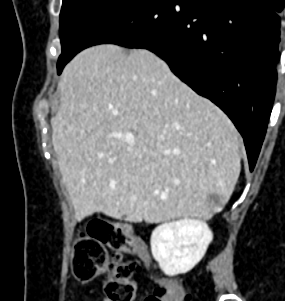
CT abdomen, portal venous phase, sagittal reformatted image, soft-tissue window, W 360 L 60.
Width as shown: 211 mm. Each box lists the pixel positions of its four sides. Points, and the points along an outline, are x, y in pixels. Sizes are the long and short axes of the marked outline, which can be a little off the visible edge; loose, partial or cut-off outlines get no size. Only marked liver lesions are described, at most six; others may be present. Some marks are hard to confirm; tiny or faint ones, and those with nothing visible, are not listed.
Two marked liver lesions are seen on this plane. (1) 16 by 12 mm hypoattenuating lesion in the right hepatic lobe, toward the back, abutting the liver capsule, within left=204, top=193, right=223, bottom=210. (2) Hypoattenuating lesion, 5 by 3 mm, in the right lobe, within left=121, top=215, right=127, bottom=218. At this size, lesion 2 is too small to characterize. Lesion 1 is hypoattenuating to the liver parenchyma by about 55 HU (75 versus 130 HU).